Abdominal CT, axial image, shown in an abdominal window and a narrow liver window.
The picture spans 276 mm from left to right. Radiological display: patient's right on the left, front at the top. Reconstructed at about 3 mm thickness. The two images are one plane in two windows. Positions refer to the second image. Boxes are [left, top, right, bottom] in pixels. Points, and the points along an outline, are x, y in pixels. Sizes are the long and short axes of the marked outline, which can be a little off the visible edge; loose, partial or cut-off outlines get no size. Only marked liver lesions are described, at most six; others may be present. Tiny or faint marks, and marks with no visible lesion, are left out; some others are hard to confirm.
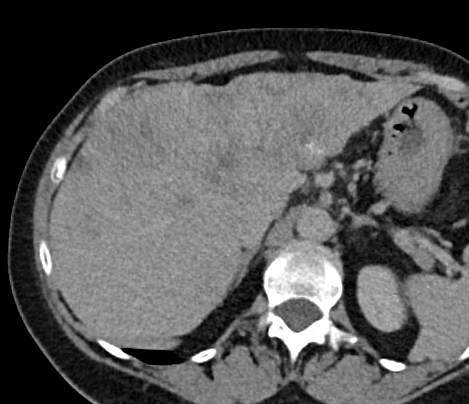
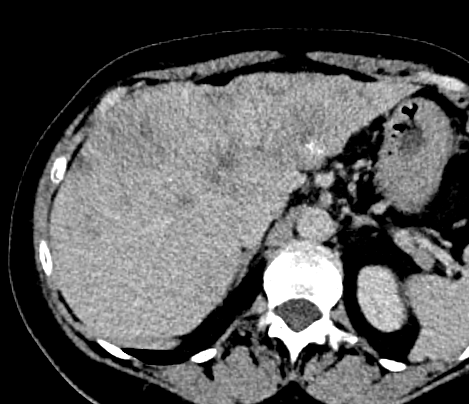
On this image: This slice shows at least six marked areas, which belong to at least five liver lesions. (1a) Heterogeneous part in the right liver lobe, toward the front, at (129, 139). (2) Heterogeneous mass lesion mainly in the left lobe, at (306, 125). (3) Hypoattenuating lesion in the liver, at (222, 167). (1b) Hypoattenuating part in the liver, subcapsular, at (218, 98). (4) 10 x 8 mm hypoattenuating focal lesion in the right hepatic lobe, outline 183,194 189,195 192,198 192,203 187,207 180,208 176,205 176,200 178,196. (5) Hypoattenuating lesion, 9 mm, in the right lobe, outline 82,158 88,160 91,165 87,170 79,171 76,166. At this size, lesion 5 is too small to characterize.
Impression: Multiple liver lesions in both lobes.